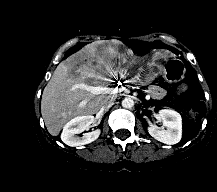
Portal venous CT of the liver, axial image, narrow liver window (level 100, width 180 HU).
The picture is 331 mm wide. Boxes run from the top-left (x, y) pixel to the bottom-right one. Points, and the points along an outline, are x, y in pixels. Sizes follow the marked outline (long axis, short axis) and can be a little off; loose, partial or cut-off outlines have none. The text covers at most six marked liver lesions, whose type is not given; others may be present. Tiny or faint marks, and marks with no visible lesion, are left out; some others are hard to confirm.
This slice shows three marked areas that join into one lesion outside it. (1a) Large hypoattenuating part, mostly in the left hepatic lobe, at (118, 56). (1b) Hypoattenuating part in the liver, at (77, 61). (1c) Hypoattenuating part in the left lobe, at (158, 62). Part 1a measures about 75 HU against about 100 HU in the liver around it. It may consist of adjoining lesions.